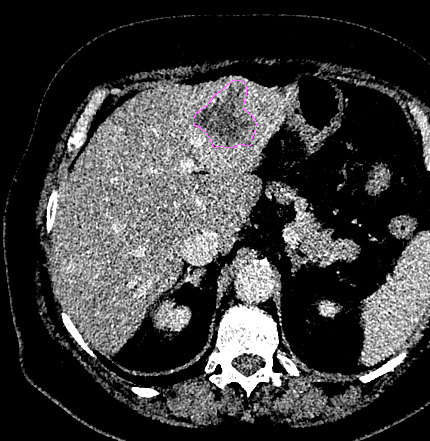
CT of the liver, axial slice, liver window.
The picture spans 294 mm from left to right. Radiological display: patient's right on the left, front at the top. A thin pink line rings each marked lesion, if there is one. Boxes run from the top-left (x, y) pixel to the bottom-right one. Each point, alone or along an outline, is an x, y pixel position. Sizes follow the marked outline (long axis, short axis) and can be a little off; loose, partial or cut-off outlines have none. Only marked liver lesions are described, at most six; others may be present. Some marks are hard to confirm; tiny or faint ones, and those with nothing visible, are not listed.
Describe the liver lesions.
A hypoattenuating mass is seen in the left liver lobe; it measures about 4.8 x 4.2 cm on this slice.
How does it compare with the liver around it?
It measures about 35 HU against about 70 HU in the liver around it.